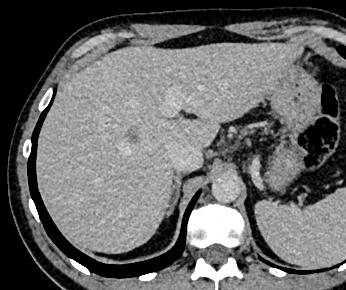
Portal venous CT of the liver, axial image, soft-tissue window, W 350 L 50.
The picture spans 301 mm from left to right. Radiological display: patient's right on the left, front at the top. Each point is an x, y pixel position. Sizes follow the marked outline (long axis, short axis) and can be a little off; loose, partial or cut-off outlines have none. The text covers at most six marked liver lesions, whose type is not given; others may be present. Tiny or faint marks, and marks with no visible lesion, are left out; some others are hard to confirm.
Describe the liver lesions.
There is a hypoattenuating, poorly enhancing lesion in the right lobe. It is larger on the slices above.
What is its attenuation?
It is hypoattenuating to the liver parenchyma by about 60 HU (45 versus 105 HU).
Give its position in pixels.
Location on the image: (133, 137).